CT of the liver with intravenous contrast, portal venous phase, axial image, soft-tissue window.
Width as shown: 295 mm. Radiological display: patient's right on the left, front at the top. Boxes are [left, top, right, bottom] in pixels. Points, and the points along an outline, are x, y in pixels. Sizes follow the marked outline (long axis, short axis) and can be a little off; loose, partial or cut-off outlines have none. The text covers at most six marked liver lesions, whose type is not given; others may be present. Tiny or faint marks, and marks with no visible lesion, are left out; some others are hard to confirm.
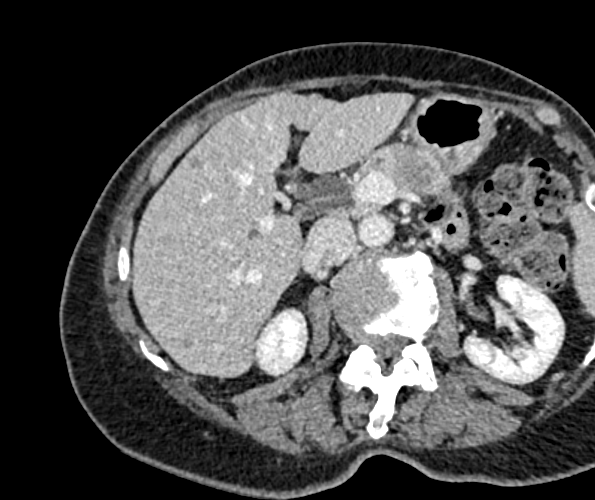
- Findings: Two marked liver lesions are seen on this slice. (1) Hypoattenuating lesion, 7 mm, in the right hepatic lobe, within [190, 157, 202, 167]. (2) 5 mm hypoattenuating focal lesion in the right lobe, within [182, 339, 191, 346]. Both are too small to characterize.
- Impression: Two liver lesions in the right lobe, the largest 7 mm on this slice.